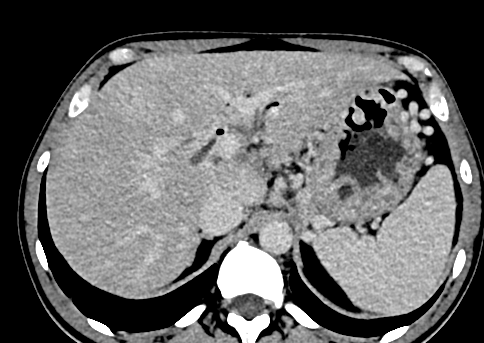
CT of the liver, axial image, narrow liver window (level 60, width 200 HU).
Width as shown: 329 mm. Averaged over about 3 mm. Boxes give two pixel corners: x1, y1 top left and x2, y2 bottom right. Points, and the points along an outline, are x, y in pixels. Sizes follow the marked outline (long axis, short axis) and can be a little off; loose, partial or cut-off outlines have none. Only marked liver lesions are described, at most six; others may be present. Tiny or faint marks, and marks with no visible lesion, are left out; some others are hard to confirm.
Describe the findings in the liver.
There is a faintly hyperattenuating focal lesion in the liver.
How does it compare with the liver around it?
It is hyperattenuating to the liver parenchyma by about 15 HU (100 versus 85 HU).
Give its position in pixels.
Position: (249, 191).